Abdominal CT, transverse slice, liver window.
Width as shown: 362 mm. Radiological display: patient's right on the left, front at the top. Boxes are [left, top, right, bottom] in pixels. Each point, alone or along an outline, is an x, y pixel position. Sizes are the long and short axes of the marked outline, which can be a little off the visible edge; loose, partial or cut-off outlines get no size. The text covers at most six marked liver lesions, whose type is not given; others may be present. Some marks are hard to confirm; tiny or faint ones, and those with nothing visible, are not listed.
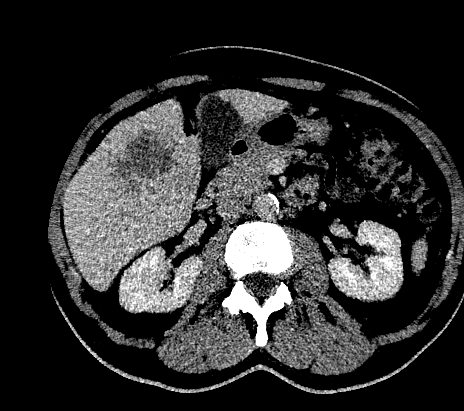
Description: This slice shows a hypoattenuating mass lesion mostly in the right hepatic lobe. This slice passes near its lower end. It measures about 45 HU against about 80 HU in the liver around it. Position: (146, 156).
Conclusion: Hypoattenuating mass lesion mostly in the right hepatic lobe on this slice.